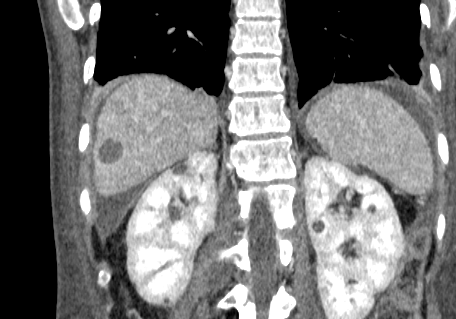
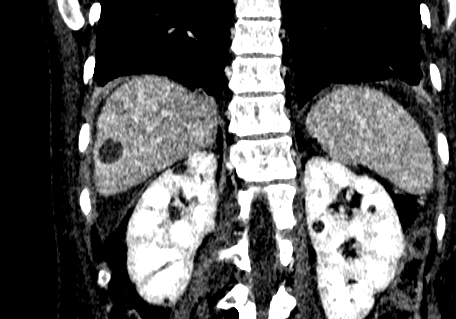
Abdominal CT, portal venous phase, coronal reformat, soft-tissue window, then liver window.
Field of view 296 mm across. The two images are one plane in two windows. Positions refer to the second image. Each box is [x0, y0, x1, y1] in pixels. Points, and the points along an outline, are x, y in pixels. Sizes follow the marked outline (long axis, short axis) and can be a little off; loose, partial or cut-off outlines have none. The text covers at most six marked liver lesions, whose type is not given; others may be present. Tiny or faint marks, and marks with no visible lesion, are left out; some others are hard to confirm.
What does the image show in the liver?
Hypoattenuating lesion in the right liver lobe, about 17 x 15 mm.
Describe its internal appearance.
Its attenuation is about 40 HU; the adjacent liver is about 120 HU. It is well defined.
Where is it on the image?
Position: [99, 139, 122, 162].